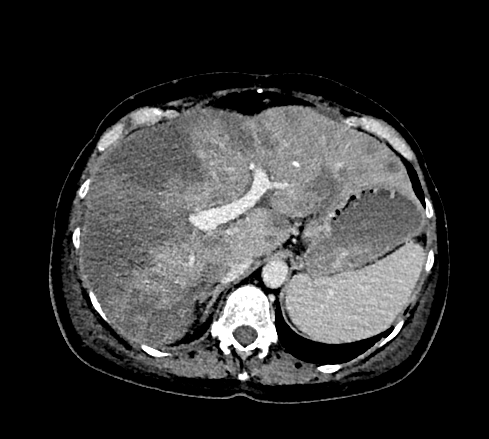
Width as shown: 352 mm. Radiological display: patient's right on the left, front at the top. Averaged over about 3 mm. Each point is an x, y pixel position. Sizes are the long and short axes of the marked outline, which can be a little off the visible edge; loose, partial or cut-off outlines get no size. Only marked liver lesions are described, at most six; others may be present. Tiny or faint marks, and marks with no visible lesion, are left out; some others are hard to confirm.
CT of the upper abdomen, axial slice, narrow liver window (level 50, width 200 HU).
{"findings": "This slice shows at least six marked areas, which belong to at least five liver lesions. (1a) Large hypoattenuating part, mostly in the right hepatic lobe, at (116, 245). (2) Hypoattenuating lesion, in the left hepatic lobe, at (327, 189). (3) Hypoattenuating mass lesion in the left liver lobe, 44 x 16 mm overall, at (240, 137). (4) Hypoattenuating lesion mainly in the left lobe, at (278, 222). (5) Round hypoattenuating lesion, 10 x 9 mm, in the left hepatic lobe, at (392, 166). (1b) Hypoattenuating part, in the liver, at (209, 242).", "appearance": "Part 1a's attenuation is about 30 HU; the adjacent liver is about 60 HU. Its outline is notched, as when neighboring lesions touch.", "impression": "Multiple liver lesions in both lobes. All are hypoattenuating to the liver."}